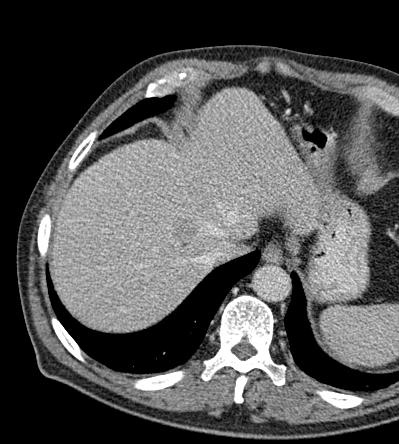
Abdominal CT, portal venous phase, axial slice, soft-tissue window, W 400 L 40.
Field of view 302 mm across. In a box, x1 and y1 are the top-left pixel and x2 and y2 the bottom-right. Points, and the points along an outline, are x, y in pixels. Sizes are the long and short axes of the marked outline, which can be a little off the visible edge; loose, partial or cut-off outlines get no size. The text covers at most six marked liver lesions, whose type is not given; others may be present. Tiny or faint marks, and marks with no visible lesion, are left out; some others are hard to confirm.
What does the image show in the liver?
Round hypoattenuating focal lesion in the liver, about 2.1 x 1.9 cm.
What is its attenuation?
It is hypoattenuating to the liver parenchyma by about 25 HU (75 versus 100 HU).
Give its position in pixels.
Outline: 179,219 190,220 197,228 196,233 186,242 185,245 182,245 181,242 173,234 174,224.